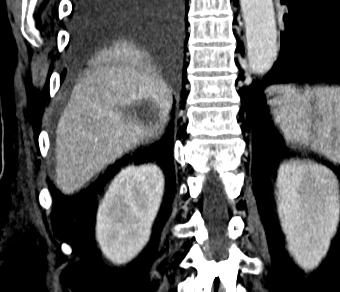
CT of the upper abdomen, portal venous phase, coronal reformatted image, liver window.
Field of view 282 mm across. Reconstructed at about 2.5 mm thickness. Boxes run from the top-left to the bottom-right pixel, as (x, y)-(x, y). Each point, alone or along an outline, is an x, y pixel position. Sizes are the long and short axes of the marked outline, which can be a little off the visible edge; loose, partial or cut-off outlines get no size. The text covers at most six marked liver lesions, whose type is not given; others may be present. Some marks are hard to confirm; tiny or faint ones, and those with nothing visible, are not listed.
Ovoid poorly enhancing, hypoattenuating mass in the right hepatic lobe, about 32 by 24 mm. It is hypoattenuating to the liver parenchyma by about 50 HU (45 versus 95 HU). Outline: (141, 99) (152, 99) (157, 102) (161, 108) (162, 123) (159, 128) (150, 129) (142, 127) (133, 119) (127, 116) (126, 113) (127, 107) (136, 100).